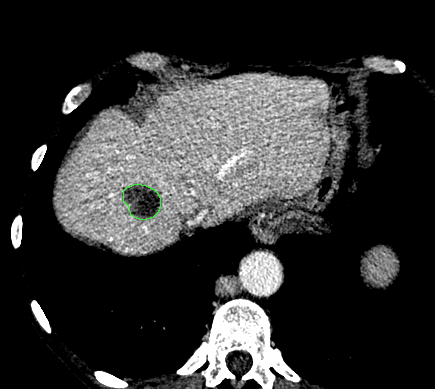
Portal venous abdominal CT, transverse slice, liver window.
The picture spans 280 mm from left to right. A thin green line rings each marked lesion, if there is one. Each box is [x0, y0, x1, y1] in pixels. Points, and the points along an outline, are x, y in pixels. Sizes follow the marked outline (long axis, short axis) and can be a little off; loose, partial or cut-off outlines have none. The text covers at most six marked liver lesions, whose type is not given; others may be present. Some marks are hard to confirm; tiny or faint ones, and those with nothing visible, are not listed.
On this image: This slice shows a hypoattenuating, poorly enhancing lesion in the liver, about 25 x 20 mm. It measures about 50 HU against about 120 HU in the liver around it. Its margin is well defined.
Conclusion: Hypoattenuating, poorly enhancing lesion in the liver, up to 2.5 cm here.